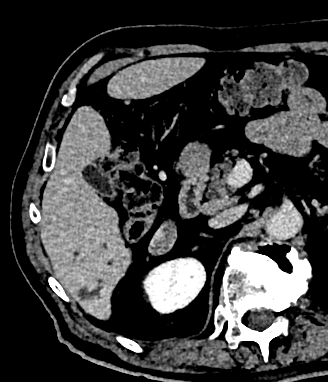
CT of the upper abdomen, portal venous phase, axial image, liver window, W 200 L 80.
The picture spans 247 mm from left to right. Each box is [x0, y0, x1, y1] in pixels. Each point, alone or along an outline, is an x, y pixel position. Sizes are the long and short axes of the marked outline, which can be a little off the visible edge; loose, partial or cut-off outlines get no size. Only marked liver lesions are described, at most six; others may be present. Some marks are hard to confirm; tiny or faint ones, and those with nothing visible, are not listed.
Hypoattenuating lesion in the right hepatic lobe, toward the back. It measures about 35 HU against about 105 HU in the liver around it. It is well circumscribed. It lies at (84, 293).